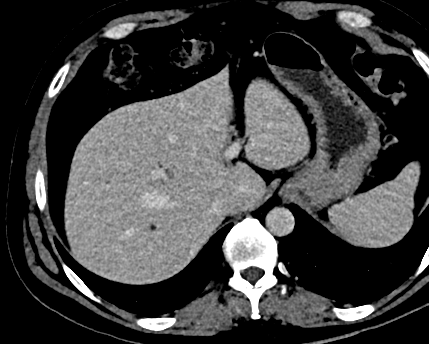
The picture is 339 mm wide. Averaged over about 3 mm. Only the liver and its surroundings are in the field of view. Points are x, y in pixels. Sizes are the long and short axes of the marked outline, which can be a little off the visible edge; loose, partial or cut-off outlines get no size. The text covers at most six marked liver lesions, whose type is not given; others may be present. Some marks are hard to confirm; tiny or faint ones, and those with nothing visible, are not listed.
Liver CT, axial image, narrow liver window (level 80, width 200 HU).
On this image: Hypoattenuating lesion in the right liver lobe, about 6 mm. At this size it is too small to characterize. It lies at (152, 227).
Impression: Hypoattenuating lesion, 6 mm, in the right liver lobe.